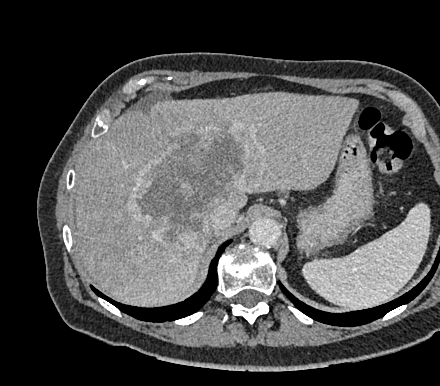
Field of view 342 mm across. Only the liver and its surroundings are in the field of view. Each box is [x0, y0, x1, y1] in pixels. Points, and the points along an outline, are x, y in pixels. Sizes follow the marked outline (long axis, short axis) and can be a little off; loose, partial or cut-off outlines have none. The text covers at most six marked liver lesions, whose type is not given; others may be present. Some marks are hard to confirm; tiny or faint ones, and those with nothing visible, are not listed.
CT of the upper abdomen with intravenous contrast, portal venous phase, axial image, abdominal window (level 40, width 400 HU).
Description: This slice shows two marked liver lesions. (1) Large lobulated hypoattenuating mass in the liver, at (178, 190). (2) Hypoattenuating lesion, in the left liver lobe, at (244, 135). Lesion 1's attenuation is about 45 HU; the adjacent liver is about 85 HU. It is partially enhancing, ranging from about 15 to 105 HU. It may consist of adjoining lesions.
Summary: Two liver lesions in both lobes on this slice.